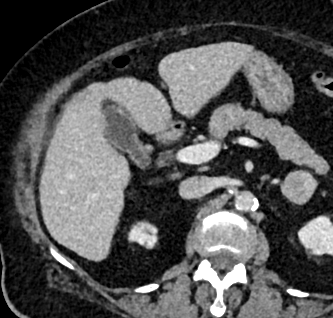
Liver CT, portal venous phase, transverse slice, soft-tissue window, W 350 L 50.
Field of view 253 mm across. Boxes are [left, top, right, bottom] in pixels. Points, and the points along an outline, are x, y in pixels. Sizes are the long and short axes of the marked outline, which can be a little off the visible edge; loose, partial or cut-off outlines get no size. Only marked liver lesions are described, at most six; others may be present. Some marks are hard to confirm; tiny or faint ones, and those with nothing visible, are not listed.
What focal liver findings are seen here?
This slice shows a hypoattenuating focal lesion in the right liver lobe, toward the front.
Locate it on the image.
Position: (84, 92).